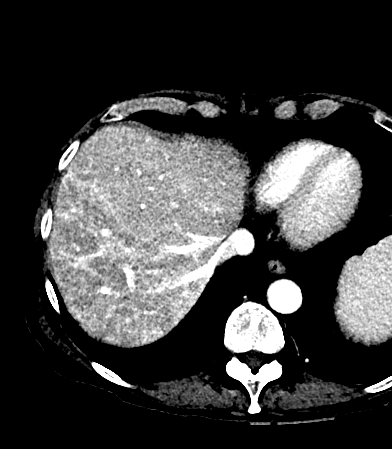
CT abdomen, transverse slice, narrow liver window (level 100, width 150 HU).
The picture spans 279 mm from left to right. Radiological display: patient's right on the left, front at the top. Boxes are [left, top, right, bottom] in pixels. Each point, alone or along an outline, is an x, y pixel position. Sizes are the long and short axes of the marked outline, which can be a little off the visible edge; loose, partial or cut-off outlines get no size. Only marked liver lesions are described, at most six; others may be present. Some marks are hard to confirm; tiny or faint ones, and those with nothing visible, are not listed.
On this image: A mildly hypoattenuating lesion is seen in the right lobe. It is hypoattenuating to the liver parenchyma by about 15 HU (105 versus 120 HU). Position: (86, 242).
Conclusion: Mildly hypoattenuating lesion in the right lobe on this slice.